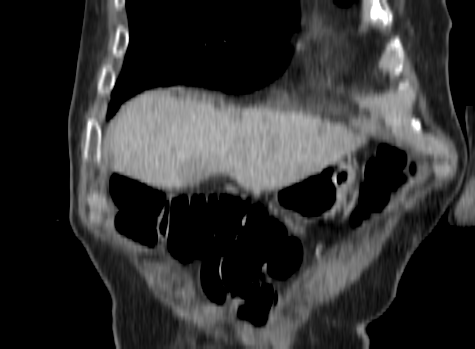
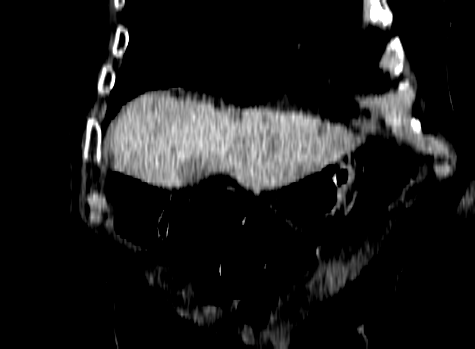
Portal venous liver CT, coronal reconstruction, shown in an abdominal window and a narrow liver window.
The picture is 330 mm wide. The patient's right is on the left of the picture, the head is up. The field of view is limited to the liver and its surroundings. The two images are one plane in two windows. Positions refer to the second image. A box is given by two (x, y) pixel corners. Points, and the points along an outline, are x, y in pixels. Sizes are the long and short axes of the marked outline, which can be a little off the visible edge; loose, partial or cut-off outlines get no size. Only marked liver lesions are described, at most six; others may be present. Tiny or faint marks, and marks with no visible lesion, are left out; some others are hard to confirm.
FINDINGS: This plane shows a hypoattenuating lesion in the left liver lobe, about 2.4 x 2.0 cm. It measures about 75 HU against about 110 HU in the liver around it. Position: (179, 151)-(210, 182).
Conclusion: Hypoattenuating lesion in the left liver lobe, 2.4 cm on this plane.